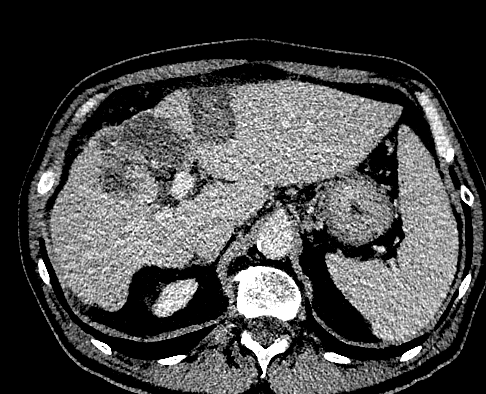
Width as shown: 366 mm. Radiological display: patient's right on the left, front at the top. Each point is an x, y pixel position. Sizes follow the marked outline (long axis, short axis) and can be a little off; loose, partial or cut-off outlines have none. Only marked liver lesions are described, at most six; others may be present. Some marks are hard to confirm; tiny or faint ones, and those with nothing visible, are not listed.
Abdominal CT, axial image, narrow liver window (level 60, width 160 HU).
One marked liver lesion appears as two separate parts on this slice. (1a) Lobulated hypoattenuating part, 76 by 52 mm overall, mainly in the right lobe, at (132, 148). (1b) Hypoattenuating part, 48 by 38 mm, mostly in the left hepatic lobe, at (213, 120). Part 1a measures about 40 HU against about 75 HU in the liver around it. It could be a cluster of lesions or two adjacent lesions that have merged.